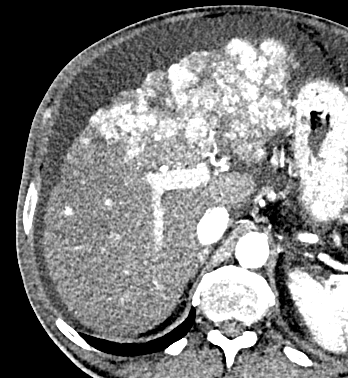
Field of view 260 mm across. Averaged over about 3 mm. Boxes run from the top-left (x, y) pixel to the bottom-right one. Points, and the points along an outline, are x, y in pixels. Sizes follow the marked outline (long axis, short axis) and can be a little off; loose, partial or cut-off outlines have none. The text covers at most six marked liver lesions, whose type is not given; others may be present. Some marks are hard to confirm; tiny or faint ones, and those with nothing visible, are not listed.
Abdominal CT, axial image, liver window.
- Findings: This slice shows two marked liver lesions. (1) Large hyperattenuating mass, in the liver, at (230, 101). (2) 1.0 x 0.9 cm hyperattenuating focal lesion in the right hepatic lobe, within (64, 205) to (75, 216).
- Appearance: Lesion 1 is hyperattenuating to the liver parenchyma by about 55 HU (80 versus 25 HU). It is heterogeneous.
- Impression: Multiple liver lesions in both lobes.